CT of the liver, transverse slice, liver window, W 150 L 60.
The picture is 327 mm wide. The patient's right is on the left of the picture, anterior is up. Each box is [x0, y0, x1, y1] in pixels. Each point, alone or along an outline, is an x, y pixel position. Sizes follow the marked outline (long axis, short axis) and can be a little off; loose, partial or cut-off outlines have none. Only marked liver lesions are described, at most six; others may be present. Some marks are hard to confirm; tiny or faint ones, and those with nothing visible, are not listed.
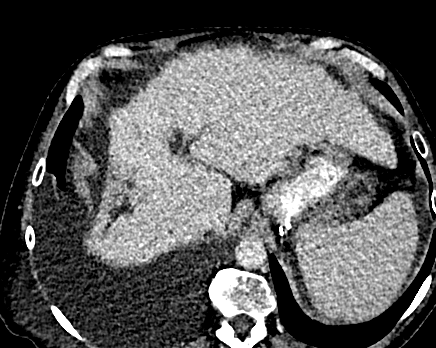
Findings: This slice shows a hypoattenuating lesion in the right hepatic lobe. Its attenuation is about 70 HU; the adjacent liver is about 90 HU. Its attenuation is heterogeneous, from about 15 to 95 HU. It lies at (123, 176).
Impression: Hypoattenuating lesion in the right hepatic lobe on this slice.